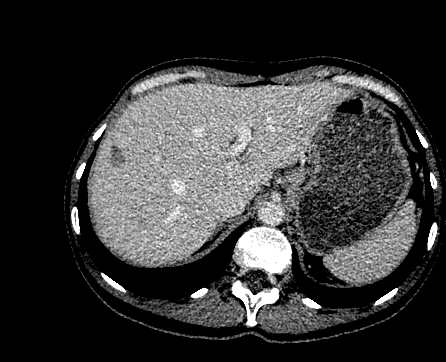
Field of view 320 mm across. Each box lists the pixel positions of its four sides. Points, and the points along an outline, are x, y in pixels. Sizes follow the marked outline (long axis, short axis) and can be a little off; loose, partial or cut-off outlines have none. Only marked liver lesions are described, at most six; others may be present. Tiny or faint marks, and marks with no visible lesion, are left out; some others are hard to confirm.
Portal venous CT of the liver, transverse slice, liver window, W 160 L 80.
- Findings: This slice shows a hypoattenuating lesion in the right hepatic lobe, about 14 x 10 mm.
- Appearance: Its attenuation is about 70 HU; the adjacent liver is about 100 HU.
- Position: Its outline runs through (113, 147) (120, 149) (124, 159) (121, 163) (116, 165) (113, 164) (110, 160) (110, 153).
- Impression: Hypoattenuating lesion in the right hepatic lobe, 1.4 cm on this slice.